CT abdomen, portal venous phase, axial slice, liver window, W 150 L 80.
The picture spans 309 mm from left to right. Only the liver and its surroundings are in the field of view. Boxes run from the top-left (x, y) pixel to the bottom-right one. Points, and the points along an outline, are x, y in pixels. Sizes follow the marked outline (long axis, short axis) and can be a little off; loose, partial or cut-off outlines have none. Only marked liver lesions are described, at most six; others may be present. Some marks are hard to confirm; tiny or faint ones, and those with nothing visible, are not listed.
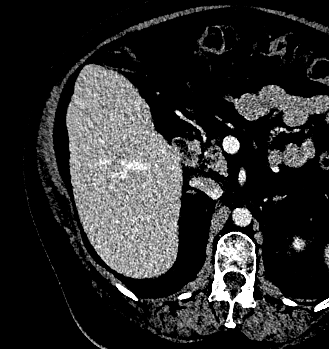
Description: No liver lesion is outlined on this slice. Liver attenuation is about 100 HU.